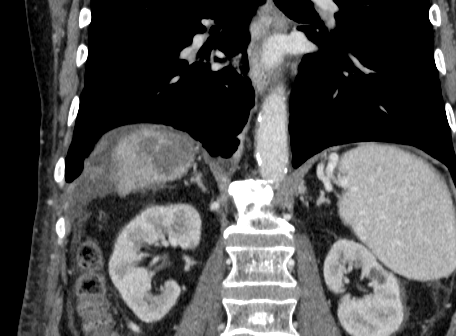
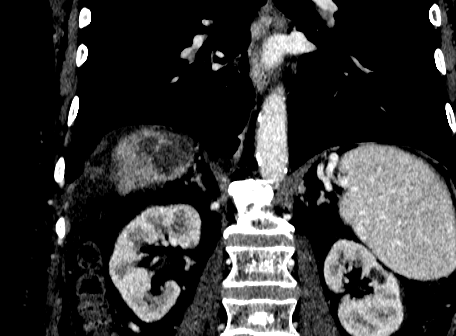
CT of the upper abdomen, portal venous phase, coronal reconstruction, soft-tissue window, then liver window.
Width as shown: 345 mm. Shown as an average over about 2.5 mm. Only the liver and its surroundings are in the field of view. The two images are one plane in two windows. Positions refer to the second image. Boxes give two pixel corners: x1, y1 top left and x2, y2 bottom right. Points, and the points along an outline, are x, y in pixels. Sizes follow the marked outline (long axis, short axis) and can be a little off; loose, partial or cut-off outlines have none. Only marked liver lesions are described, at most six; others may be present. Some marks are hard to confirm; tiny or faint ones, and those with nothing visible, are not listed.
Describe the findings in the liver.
A hypoattenuating, poorly enhancing lesion is seen in the right liver lobe, subcapsular; it measures about 41 by 34 mm on this plane.
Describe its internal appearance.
It is hypoattenuating to the liver parenchyma by about 40 HU (50 versus 90 HU).
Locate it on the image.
Outline: 167,131 177,132 178,134 185,136 192,146 192,154 188,162 170,175 163,174 162,172 156,170 151,161 140,154 139,151 139,144 142,139 149,138 150,136 154,136 155,138 157,138 158,136 164,134.